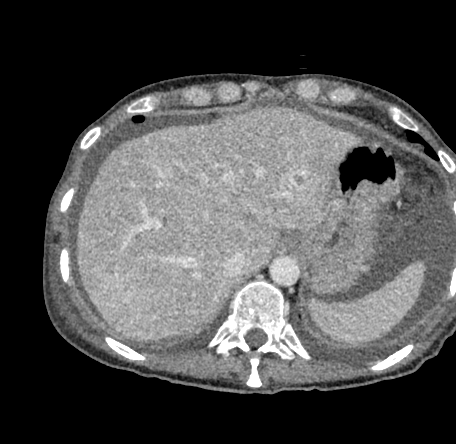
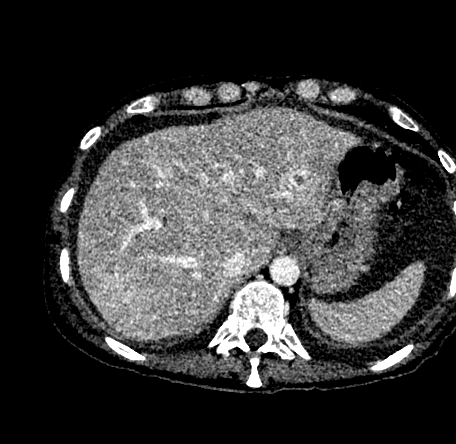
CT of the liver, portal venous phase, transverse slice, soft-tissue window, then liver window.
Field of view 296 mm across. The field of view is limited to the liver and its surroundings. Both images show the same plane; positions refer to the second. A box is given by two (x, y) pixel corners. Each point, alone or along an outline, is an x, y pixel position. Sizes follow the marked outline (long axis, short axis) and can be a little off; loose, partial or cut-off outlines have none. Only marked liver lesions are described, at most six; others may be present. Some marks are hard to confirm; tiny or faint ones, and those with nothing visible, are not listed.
There is a hypoattenuating lesion in the left liver lobe. This slice passes near its upper end. Position: (299, 179).